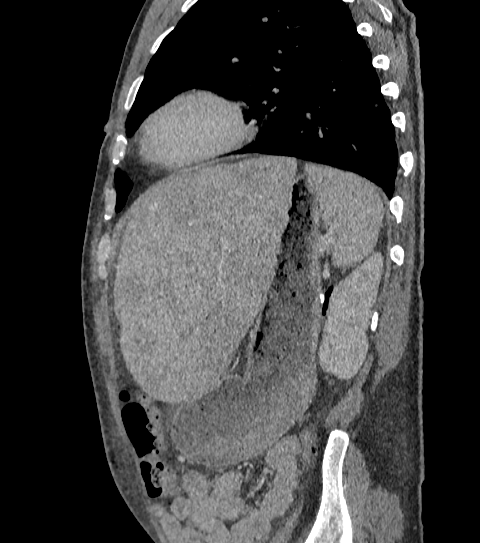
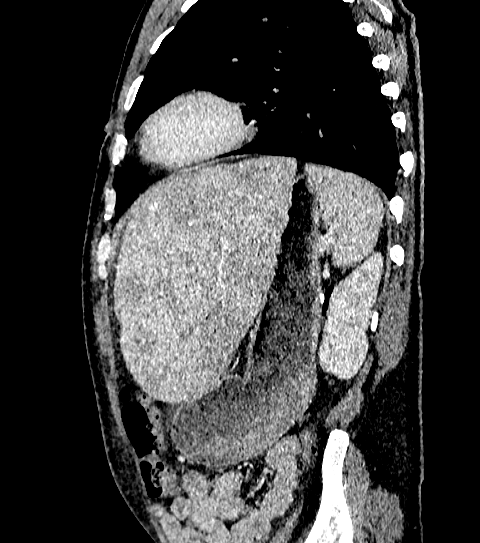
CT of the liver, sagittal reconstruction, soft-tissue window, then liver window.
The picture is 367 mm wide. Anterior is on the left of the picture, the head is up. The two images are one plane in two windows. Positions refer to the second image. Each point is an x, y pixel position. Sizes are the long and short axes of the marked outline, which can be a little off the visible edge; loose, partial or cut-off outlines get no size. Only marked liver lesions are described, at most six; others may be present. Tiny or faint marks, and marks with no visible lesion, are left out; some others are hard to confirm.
Description: There are at least three marked areas on this plane; they are parts of at least two liver lesions. (1a) Faintly hypoattenuating part in the left hepatic lobe, at (132, 287). (1b) Faintly hypoattenuating part, in the left hepatic lobe, at (146, 345). (2) Hypoattenuating focal lesion, in the left lobe, at (276, 217). Part 1a's attenuation is about 65 HU; the adjacent liver is about 80 HU. It may consist of adjoining lesions.
IMPRESSION: Multiple liver lesions in the left lobe. All are hypoattenuating to the liver.